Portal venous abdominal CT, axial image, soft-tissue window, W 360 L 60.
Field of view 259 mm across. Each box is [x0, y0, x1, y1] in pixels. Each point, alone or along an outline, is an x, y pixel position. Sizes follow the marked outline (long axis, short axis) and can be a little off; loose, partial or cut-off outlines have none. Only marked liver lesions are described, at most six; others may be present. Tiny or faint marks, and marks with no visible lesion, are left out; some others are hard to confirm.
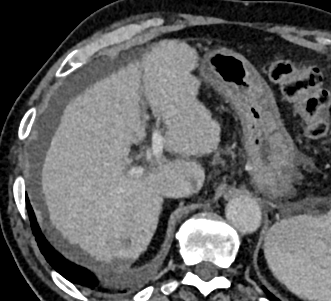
Findings: A round hypoattenuating, poorly enhancing focal lesion is seen in the right hepatic lobe, posteriorly. This slice passes near its upper end. It is hypoattenuating to the liver parenchyma by about 40 HU (55 versus 95 HU). It lies at (124, 242).
IMPRESSION: Round hypoattenuating, poorly enhancing focal lesion in the right hepatic lobe.